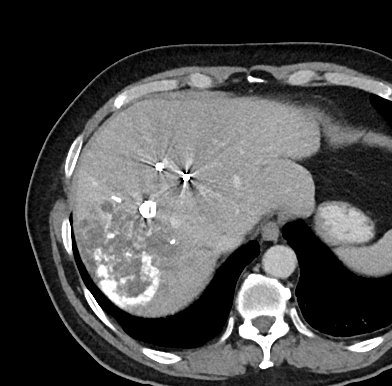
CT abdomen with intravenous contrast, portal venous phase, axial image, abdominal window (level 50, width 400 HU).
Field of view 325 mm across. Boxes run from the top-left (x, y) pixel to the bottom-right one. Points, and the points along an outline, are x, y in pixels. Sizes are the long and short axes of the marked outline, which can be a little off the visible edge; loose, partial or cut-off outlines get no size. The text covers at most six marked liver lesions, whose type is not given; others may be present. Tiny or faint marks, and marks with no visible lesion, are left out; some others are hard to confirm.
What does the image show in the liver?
A large heterogeneous lesion is seen in the right hepatic lobe.
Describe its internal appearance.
Its attenuation is heterogeneous, from about 35 to 245 HU. It contains markedly hyperattenuating material (over 300 HU) at (107, 286).
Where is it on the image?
Location on the image: (138, 269).